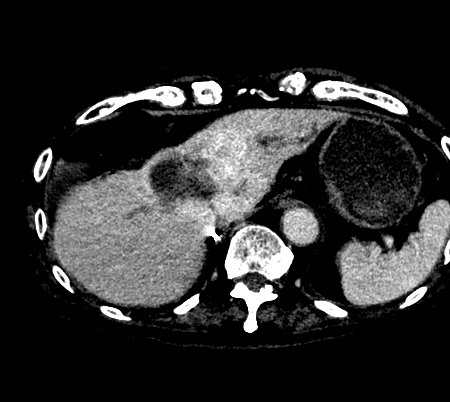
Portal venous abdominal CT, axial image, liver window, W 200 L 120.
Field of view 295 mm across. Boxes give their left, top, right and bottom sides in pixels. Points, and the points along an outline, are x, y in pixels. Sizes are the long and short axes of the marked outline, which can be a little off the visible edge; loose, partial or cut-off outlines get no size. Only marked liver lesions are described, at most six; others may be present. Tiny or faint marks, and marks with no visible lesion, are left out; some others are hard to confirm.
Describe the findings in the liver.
Lesion with heterogeneous enhancement in the liver, about 73 x 61 mm.
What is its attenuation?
It ranges from about 40 to 190 HU.
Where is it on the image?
It lies within left=150, top=128, right=259, bottom=219.